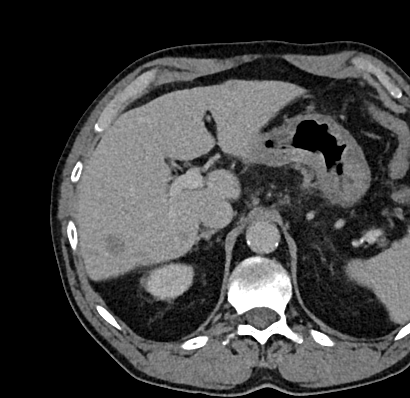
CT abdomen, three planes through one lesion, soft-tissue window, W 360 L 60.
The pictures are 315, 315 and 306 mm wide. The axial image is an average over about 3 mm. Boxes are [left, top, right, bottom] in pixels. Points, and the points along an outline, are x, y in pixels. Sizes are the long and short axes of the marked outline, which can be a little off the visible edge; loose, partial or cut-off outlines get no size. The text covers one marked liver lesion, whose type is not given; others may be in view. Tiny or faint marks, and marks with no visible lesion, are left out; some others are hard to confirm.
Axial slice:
A hypoattenuating focal lesion is seen in the right liver lobe; it measures about 1.8 x 1.4 cm on this slice. Its attenuation is about 55 HU; the adjacent liver is about 85 HU. Its edge follows 109,234 118,236 123,240 125,247 121,253 113,254 105,248 104,238.
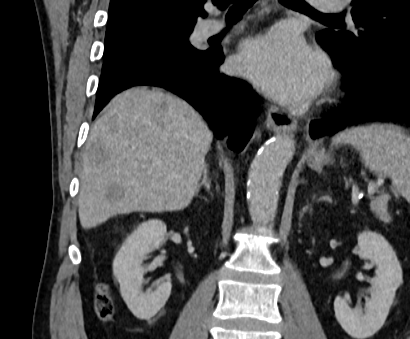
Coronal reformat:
1.7 x 1.5 cm. Its edge follows 111,183 117,183 124,190 123,198 117,200 116,202 109,202 104,198 104,188 110,185.
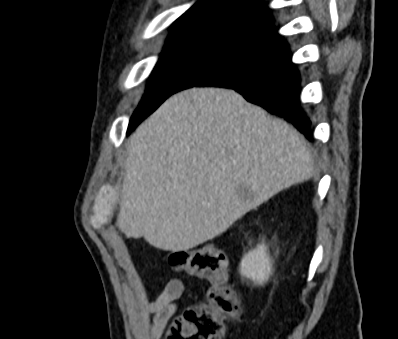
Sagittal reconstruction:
1.8 x 1.4 cm. Its edge follows 239,183 245,183 246,185 252,188 254,191 254,198 252,202 241,202 236,197 235,187.
IMPRESSION: The lesion spans 18 mm transverse, 16 mm anteroposterior and 15 mm craniocaudal, volume about 2.2 mL.